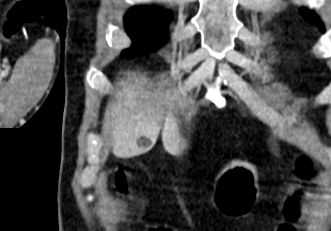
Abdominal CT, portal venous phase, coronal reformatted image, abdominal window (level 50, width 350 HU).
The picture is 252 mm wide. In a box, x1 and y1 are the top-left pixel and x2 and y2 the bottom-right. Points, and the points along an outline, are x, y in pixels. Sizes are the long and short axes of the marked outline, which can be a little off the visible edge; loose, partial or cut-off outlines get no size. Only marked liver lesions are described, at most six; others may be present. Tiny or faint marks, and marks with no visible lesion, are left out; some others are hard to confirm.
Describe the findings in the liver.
Round hypoattenuating lesion in the liver, about 1.1 x 1.0 cm.
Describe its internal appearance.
It measures about 20 HU against about 120 HU in the liver around it. It is well circumscribed.
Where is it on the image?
It lies within x1=137 y1=135 x2=151 y2=147.